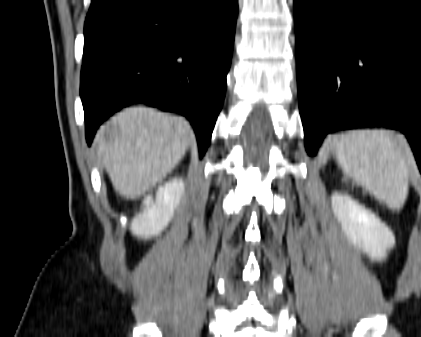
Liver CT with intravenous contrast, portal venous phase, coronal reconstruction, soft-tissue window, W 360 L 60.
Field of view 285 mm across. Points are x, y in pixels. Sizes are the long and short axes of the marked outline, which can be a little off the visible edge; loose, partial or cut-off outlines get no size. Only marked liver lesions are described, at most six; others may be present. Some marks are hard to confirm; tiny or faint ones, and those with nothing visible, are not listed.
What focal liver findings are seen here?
This plane shows a hypoattenuating focal lesion in the right hepatic lobe, subcapsular, about 1.4 x 1.1 cm.
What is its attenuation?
It is hypoattenuating to the liver parenchyma by about 35 HU (75 versus 110 HU).
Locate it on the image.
Position: (111, 133).